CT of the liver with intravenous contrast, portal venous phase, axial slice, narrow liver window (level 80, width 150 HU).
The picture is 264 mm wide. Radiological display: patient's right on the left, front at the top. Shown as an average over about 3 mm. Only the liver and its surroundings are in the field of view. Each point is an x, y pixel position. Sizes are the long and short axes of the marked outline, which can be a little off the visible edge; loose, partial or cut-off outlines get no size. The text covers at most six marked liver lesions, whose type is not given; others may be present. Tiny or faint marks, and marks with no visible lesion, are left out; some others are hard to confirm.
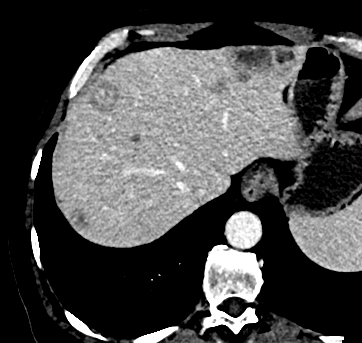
On this image: This slice shows five marked liver lesions. (1) Oval hypoattenuating mass lesion, 4.6 x 2.6 cm, in the left lobe, subcapsular, at (248, 63). (2) Rounded faintly hypoattenuating lesion, 2.4 x 2.3 cm, mostly in the right hepatic lobe, at (104, 96). (3) Hypoattenuating lesion in the left lobe, at (220, 86). (4) 0.7 cm hypoattenuating lesion in the liver, at (136, 138). (5) Hypoattenuating focal lesion in the right liver lobe, at (80, 218). At this size, lesion 4 is too small to characterize. Lesion 1's attenuation is about 60 HU; the adjacent liver is about 100 HU. It is partially enhancing, ranging from about 35 to 95 HU.
Impression: Five liver lesions in both lobes, the largest 4.6 cm on this slice. All are hypoattenuating to the liver.